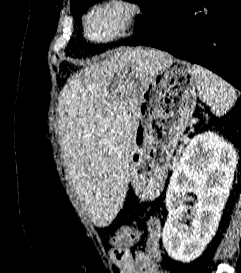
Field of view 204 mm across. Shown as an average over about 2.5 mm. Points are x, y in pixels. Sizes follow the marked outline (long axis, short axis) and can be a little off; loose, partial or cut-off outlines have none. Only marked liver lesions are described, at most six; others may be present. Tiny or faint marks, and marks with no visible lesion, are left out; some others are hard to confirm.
Portal venous liver CT, sagittal reformat, liver window.
Findings: This plane shows a slightly hypoattenuating mass lesion in the liver, about 32 x 26 mm. It measures about 70 HU against about 85 HU in the liver around it. Location on the image: (124, 82).
Impression: Slightly hypoattenuating mass lesion in the liver, 3.2 cm on this plane.